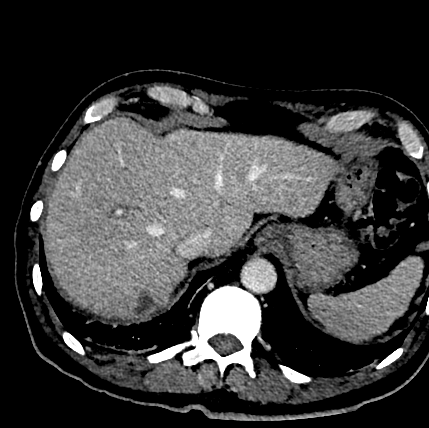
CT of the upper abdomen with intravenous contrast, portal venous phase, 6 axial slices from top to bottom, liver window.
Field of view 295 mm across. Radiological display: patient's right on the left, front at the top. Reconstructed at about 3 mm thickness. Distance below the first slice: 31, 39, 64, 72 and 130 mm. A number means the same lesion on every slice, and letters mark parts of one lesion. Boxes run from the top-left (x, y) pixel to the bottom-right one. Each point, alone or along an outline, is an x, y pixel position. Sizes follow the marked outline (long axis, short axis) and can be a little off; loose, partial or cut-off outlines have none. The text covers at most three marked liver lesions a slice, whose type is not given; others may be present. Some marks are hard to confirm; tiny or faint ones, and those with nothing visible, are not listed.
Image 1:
(1) This slice shows a hypoattenuating, poorly enhancing lesion in the right liver lobe, toward the back. Its attenuation is about 40 HU; the adjacent liver is about 80 HU. It lies at (148, 303).
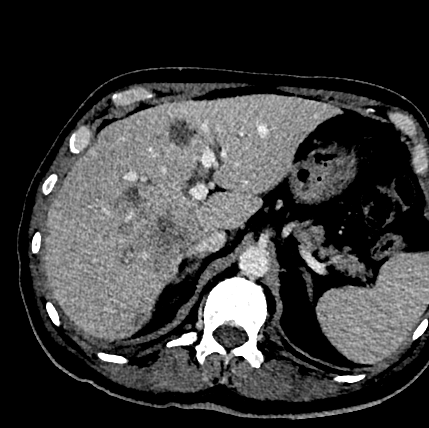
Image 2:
This slice shows at least three marked liver lesions. (2) Faintly hypoattenuating lesion mainly in the right lobe, at (171, 235). (3) 20 by 20 mm round poorly enhancing, hypoattenuating lesion in the liver, within (168, 119) to (196, 146). (4) Round hypoattenuating, poorly enhancing lesion, 14 by 12 mm, in the right lobe, within (124, 187) to (141, 205). Lesion 2 is hypoattenuating to the liver parenchyma by about 15 HU (75 versus 90 HU).
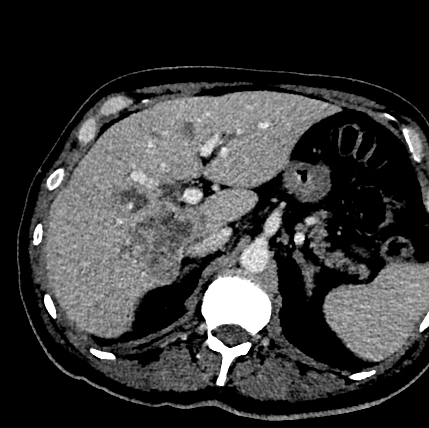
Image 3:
Three marked liver lesions are seen on this slice. (2) 51 by 41 mm hypoattenuating mass mainly in the right lobe, within (131, 207) to (202, 279). (4) 21 by 17 mm rounded poorly enhancing, hypoattenuating focal lesion in the right lobe, within (120, 186) to (148, 211). (3) Round hypoattenuating lesion in the liver, at (186, 130). It is larger on the slices above. Lesion 2 is hypoattenuating to the liver parenchyma by about 25 HU (65 versus 90 HU).
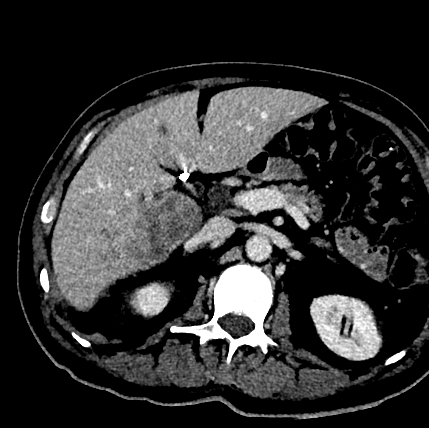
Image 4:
Two focal liver lesions are marked on this slice. (2) Poorly enhancing, hypoattenuating mass lesion, 58 by 37 mm, mostly in the right hepatic lobe, subcapsular, within (125, 194) to (199, 265). (5) 7 mm hypoattenuating focal lesion in the liver, within (158, 125) to (167, 134). At this size, lesion 5 is too small to characterize. Lesion 2 measures about 60 HU against about 95 HU in the liver around it.
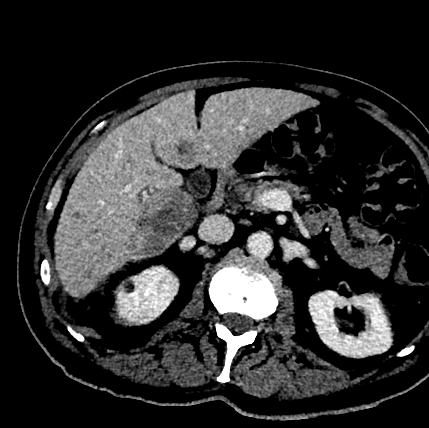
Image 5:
This slice shows four marked liver lesions. (2) 53 by 32 mm poorly enhancing, hypoattenuating mass mostly in the right hepatic lobe, subcapsular, within (131, 192) to (196, 255). (6) 17 by 14 mm hypoattenuating lesion in the liver, within (176, 140) to (196, 163). (7) Hypoattenuating lesion, 4 mm, in the right hepatic lobe, posteriorly, within (87, 272) to (90, 277). Lesion 7 is too small to characterize. Lesion 2's attenuation is about 55 HU; the adjacent liver is about 95 HU.
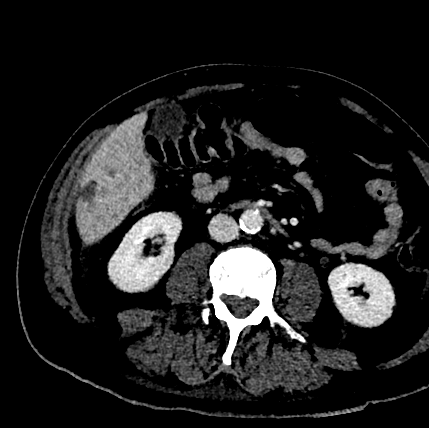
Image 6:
Two marked liver lesions are seen on this slice. (8) 16 by 12 mm oval hypoattenuating focal lesion in the right liver lobe, within (78, 181) to (96, 201). (9) 5 mm hypoattenuating focal lesion in the right hepatic lobe, within (108, 169) to (114, 175). Lesion 9 is too small to characterize. Lesion 8 measures about 35 HU against about 90 HU in the liver around it. Its margin is well defined.
Summary: The scan holds more than 15 marked liver lesions.